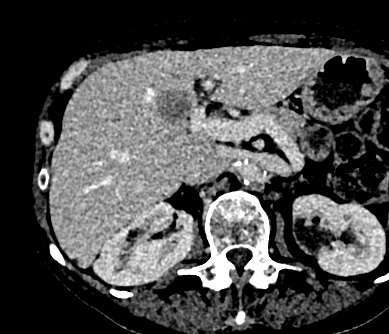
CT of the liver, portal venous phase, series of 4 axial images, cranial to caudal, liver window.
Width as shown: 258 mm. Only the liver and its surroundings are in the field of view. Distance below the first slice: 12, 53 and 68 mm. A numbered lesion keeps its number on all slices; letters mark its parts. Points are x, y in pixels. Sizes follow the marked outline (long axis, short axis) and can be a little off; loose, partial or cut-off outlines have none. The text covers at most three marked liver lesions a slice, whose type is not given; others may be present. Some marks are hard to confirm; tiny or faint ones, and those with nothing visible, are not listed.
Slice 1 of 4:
(1) Round hypoattenuating focal lesion in the liver, about 2.5 x 2.4 cm. It is hypoattenuating to the liver parenchyma by about 30 HU (65 versus 95 HU).
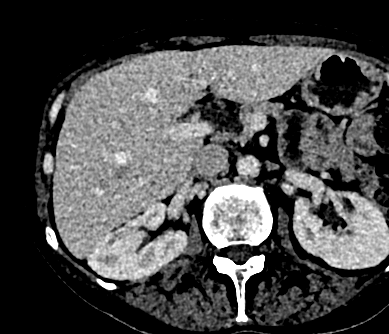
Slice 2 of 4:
(2) There is a hypoattenuating focal lesion in the right hepatic lobe, measuring about 0.9 x 0.7 cm. Position: (121, 172).
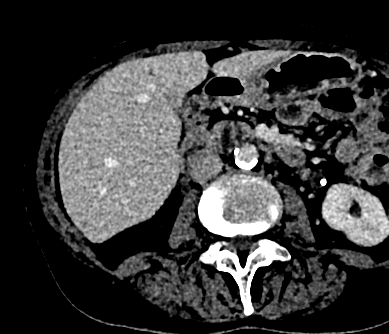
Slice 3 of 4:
No focal liver lesion is marked on this slice. The liver measures about 95 HU.
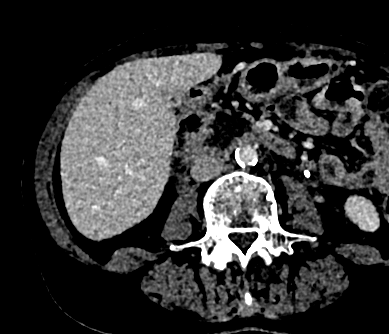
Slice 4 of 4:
No liver lesion is outlined on this slice. Liver attenuation is about 95 HU.
IMPRESSION: Two marked liver lesions are seen on these slices. The largest is 2.3 x 2.3 x 2.0 cm in extent (transverse x anteroposterior x craniocaudal), about 5.8 mL.